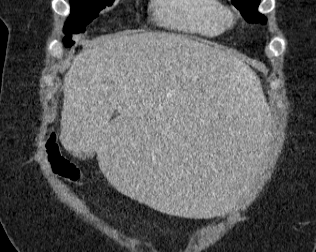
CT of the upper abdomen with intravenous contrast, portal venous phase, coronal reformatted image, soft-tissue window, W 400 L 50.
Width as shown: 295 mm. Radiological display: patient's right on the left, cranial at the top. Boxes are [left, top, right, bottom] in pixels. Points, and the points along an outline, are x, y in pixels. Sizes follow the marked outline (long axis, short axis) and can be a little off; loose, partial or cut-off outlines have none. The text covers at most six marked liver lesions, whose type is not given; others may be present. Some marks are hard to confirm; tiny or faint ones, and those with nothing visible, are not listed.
- Findings: Two focal liver lesions are marked on this plane. (1) Hypoattenuating lesion, in the liver, at (83, 155). (2) Hypoattenuating focal lesion in the liver, at (106, 80).
- Impression: Two liver lesions on this plane.